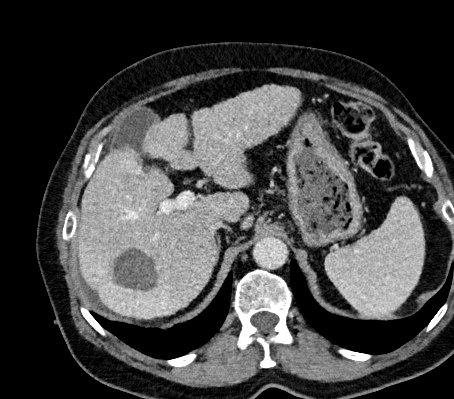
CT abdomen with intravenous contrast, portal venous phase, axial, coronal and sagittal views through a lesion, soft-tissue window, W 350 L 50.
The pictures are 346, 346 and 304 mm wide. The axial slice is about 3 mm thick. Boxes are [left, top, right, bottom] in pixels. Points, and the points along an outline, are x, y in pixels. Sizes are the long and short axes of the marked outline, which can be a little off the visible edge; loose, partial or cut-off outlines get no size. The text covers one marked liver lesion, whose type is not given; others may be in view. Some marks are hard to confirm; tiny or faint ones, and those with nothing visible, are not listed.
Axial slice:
This slice shows a rounded hypoattenuating lesion in the right liver lobe, toward the back, about 37 by 31 mm. It is hypoattenuating to the liver parenchyma by about 85 HU (30 versus 115 HU). Its margin is well defined. Position: [113, 249, 157, 290].
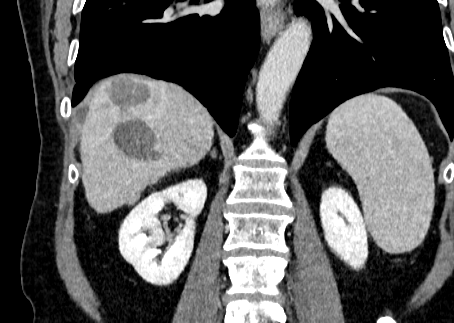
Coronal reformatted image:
41 by 29 mm. It lies within [113, 118, 160, 159].
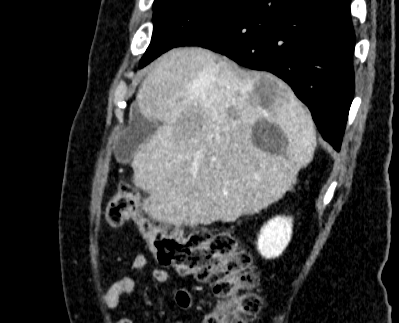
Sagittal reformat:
34 by 24 mm. Its bounding box is [252, 118, 287, 155].
IMPRESSION: The lesion spans 37 mm transverse, 32 mm anteroposterior and 35 mm craniocaudal, volume about 19 mL.